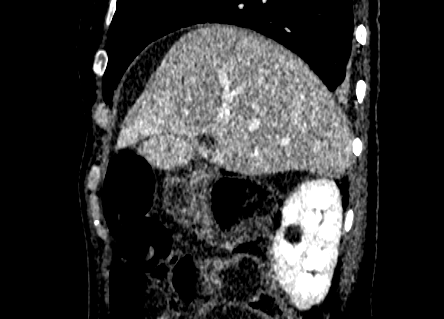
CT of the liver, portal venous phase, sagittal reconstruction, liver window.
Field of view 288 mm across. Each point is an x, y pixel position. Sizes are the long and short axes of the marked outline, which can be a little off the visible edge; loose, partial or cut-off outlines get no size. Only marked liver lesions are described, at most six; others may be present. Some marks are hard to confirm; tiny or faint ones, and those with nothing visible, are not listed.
This plane shows an ovoid poorly enhancing, hypoattenuating focal lesion in the right hepatic lobe, about 14 by 11 mm. It measures about 55 HU against about 115 HU in the liver around it. It is well defined. It lies at (206, 141).